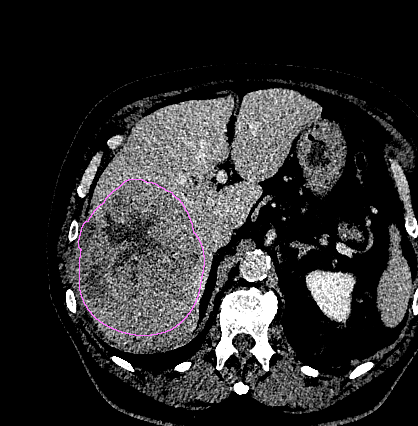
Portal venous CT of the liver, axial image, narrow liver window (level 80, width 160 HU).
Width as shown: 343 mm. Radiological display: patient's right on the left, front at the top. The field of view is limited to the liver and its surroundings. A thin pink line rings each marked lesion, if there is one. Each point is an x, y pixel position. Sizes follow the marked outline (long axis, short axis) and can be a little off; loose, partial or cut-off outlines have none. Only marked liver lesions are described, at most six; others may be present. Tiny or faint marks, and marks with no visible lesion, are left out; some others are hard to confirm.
Findings: There is a faintly hypoattenuating lesion mostly in the right hepatic lobe, measuring about 12.8 x 10.3 cm. It measures about 65 HU against about 80 HU in the liver around it.
Conclusion: Faintly hypoattenuating lesion mostly in the right hepatic lobe, 12.8 cm on this slice.